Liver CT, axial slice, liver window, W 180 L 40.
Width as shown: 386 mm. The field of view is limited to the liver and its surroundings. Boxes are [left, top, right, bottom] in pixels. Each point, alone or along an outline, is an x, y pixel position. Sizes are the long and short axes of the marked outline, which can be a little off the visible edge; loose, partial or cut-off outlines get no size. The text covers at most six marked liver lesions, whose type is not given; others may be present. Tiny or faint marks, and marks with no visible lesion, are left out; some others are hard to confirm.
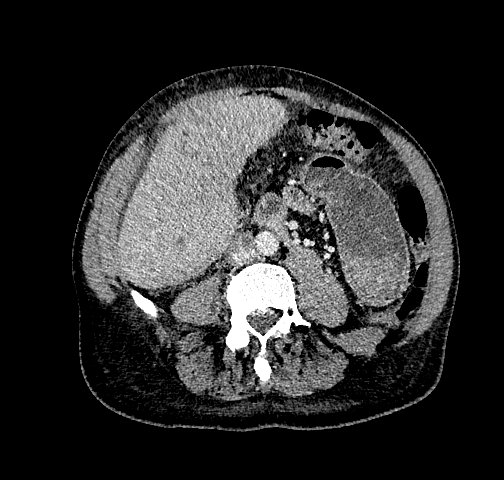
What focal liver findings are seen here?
There is a hypoattenuating focal lesion in the right liver lobe. This slice passes near its lower end.
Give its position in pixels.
Position: (180, 242).